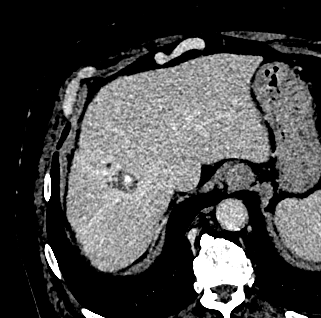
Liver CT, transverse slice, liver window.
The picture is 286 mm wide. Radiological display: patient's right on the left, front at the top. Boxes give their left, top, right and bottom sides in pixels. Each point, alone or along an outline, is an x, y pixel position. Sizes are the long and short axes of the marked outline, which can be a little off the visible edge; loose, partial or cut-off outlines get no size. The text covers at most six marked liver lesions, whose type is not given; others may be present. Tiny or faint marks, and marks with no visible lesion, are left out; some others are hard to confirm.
FINDINGS: This slice shows two marked liver lesions. (1) Hypoattenuating focal lesion, in the right liver lobe, at (125, 182). (2) Hypoattenuating lesion, 4 mm, in the right hepatic lobe, within left=107, top=164, right=110, bottom=167. At this size, lesion 2 is too small to characterize. Lesion 1 measures about 70 HU against about 100 HU in the liver around it.
IMPRESSION: Two liver lesions in the right lobe on this slice.